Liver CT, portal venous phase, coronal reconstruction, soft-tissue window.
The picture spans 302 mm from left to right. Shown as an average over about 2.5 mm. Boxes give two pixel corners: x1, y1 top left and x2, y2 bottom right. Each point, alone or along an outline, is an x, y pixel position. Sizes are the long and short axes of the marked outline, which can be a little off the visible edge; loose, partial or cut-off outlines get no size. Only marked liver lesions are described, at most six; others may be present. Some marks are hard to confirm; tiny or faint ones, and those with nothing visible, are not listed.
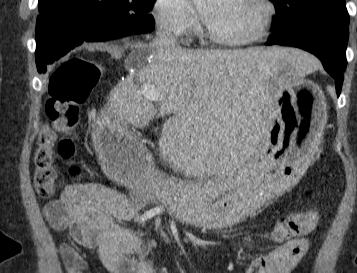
This plane shows a lobulated poorly enhancing, hypoattenuating lesion in the liver. It is hypoattenuating to the liver parenchyma by about 35 HU (55 versus 90 HU). It may consist of adjoining lesions. Location on the image: (286, 76).